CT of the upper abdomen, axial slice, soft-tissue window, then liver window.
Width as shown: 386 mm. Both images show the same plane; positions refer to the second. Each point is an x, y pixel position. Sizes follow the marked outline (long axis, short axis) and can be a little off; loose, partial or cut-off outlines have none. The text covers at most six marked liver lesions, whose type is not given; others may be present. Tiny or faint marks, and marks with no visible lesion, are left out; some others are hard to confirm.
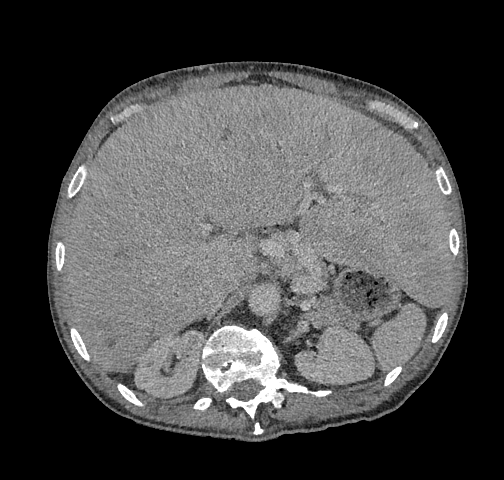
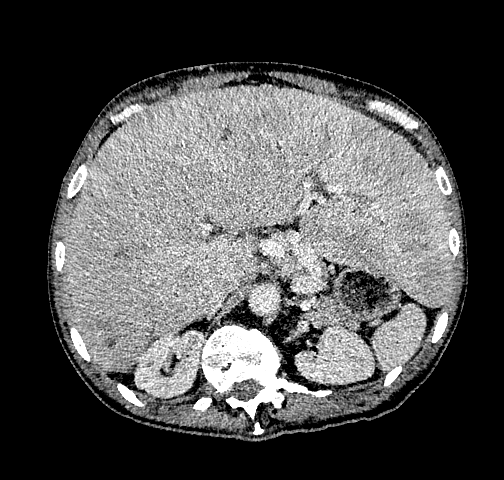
Description: At least five marked liver lesions are seen on this slice. (1) Large slightly hypoattenuating lesion, in the left hepatic lobe, at (357, 248). (2) Slightly hypoattenuating lesion, in the left lobe, at (273, 118). (3) Round hypoattenuating lesion, 1.0 x 0.8 cm, in the right liver lobe, posteriorly, at (110, 342). (4) 1.0 x 0.8 cm oval hypoattenuating lesion in the left hepatic lobe, at (226, 132). (5) Hypoattenuating lesion, in the right hepatic lobe, at (120, 253). It is larger on the slices below. Lesion 1 measures about 60 HU against about 75 HU in the liver around it. Its outline is notched, as when neighboring lesions touch.
Conclusion: Multiple liver lesions in both lobes. All are hypoattenuating to the liver.